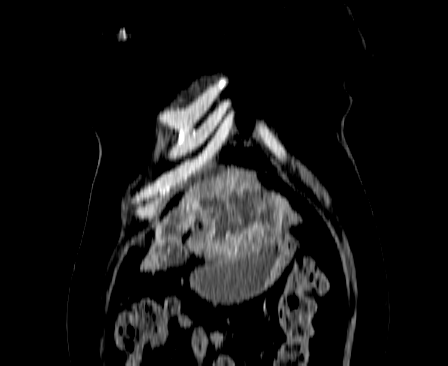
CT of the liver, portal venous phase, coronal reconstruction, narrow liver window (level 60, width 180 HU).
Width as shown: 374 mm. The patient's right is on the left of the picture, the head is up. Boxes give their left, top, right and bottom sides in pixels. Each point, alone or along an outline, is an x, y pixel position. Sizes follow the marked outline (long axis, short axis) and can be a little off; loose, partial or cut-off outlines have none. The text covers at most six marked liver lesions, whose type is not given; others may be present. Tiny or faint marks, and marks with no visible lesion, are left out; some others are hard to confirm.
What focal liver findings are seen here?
Large mildly hypoattenuating lesion in the left lobe, subcapsular.
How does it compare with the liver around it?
It measures about 45 HU against about 60 HU in the liver around it. It enhances only in part, measuring from about 20 to 80 HU. Its outline is notched, as when neighboring lesions touch.
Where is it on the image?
It lies at (253, 213).